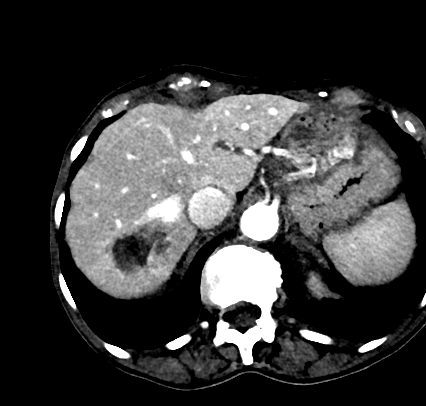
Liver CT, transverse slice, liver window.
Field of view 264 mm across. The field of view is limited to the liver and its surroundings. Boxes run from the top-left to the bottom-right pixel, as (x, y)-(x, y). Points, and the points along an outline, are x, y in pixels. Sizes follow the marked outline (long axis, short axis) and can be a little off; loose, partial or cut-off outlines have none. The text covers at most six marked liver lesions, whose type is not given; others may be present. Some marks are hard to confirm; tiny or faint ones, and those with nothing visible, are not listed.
On this image: This slice shows a hypoattenuating lesion in the right liver lobe. It is hypoattenuating to the liver parenchyma by about 70 HU (50 versus 120 HU). It is heterogeneous, ranging from about 25 to 85 HU. Location on the image: (130, 252).
Summary: Hypoattenuating lesion in the right liver lobe.